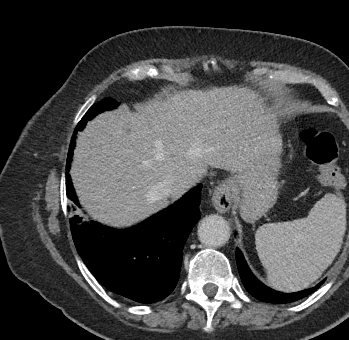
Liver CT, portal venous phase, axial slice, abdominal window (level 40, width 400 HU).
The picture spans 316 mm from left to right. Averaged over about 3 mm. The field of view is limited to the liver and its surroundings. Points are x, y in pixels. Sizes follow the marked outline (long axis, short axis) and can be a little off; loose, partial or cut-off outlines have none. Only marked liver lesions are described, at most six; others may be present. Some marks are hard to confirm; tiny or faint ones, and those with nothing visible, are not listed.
Description: This slice shows a hypoattenuating lesion in the liver, about 5 mm. At this size it is too small to characterize. It lies at (127, 130).
Summary: Hypoattenuating lesion in the liver, up to 5 mm here.